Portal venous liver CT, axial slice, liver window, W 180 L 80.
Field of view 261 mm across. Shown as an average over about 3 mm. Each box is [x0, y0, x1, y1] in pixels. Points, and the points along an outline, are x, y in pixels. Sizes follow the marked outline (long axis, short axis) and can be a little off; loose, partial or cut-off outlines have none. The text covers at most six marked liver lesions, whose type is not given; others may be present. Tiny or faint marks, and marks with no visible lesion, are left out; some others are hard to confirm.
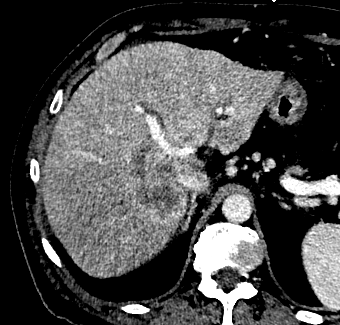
FINDINGS: One marked liver lesion appears as two separate parts on this slice. (1a) Hypoattenuating part, 55 x 37 mm, mostly in the right hepatic lobe, outline 145,144 152,145 160,155 175,159 180,164 174,180 174,185 180,194 180,199 177,206 168,212 160,212 151,207 146,206 140,201 137,196 137,181 131,173 132,157 135,152. (1b) Hypoattenuating part in the left hepatic lobe, at (229, 135). Part 1a is hypoattenuating to the liver parenchyma by about 25 HU (70 versus 95 HU). It shows heterogeneous contrast enhancement, from about 45 to 105 HU.